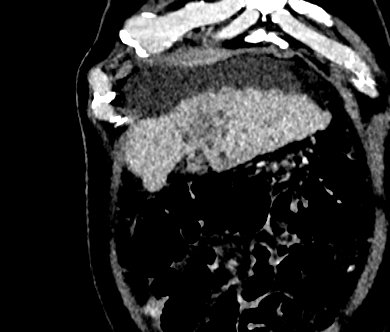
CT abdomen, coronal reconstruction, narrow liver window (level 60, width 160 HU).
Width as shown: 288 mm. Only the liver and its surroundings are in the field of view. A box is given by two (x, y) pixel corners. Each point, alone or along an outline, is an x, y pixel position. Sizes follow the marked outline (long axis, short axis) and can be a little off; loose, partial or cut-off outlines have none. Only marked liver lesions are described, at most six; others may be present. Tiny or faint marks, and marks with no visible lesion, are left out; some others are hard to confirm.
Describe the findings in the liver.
Lobulated hypoattenuating mass in the left hepatic lobe.
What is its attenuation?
Its attenuation is about 60 HU; the adjacent liver is about 80 HU. Its outline is notched, as when neighboring lesions touch.
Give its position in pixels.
It lies at (207, 128).